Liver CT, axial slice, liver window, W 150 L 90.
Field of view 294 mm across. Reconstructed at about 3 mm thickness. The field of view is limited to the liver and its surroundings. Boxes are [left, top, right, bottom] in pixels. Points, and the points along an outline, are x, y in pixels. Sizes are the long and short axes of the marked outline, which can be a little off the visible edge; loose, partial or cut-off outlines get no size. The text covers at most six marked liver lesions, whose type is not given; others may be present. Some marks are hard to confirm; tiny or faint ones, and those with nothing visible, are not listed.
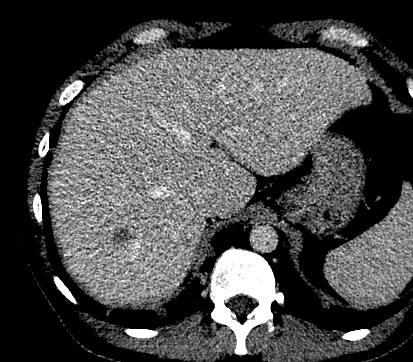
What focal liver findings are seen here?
This slice shows an ovoid hypoattenuating lesion in the right hepatic lobe, about 1.4 x 1.1 cm.
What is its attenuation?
Its attenuation is about 60 HU; the adjacent liver is about 100 HU.
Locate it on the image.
It lies within [112, 228, 131, 243].